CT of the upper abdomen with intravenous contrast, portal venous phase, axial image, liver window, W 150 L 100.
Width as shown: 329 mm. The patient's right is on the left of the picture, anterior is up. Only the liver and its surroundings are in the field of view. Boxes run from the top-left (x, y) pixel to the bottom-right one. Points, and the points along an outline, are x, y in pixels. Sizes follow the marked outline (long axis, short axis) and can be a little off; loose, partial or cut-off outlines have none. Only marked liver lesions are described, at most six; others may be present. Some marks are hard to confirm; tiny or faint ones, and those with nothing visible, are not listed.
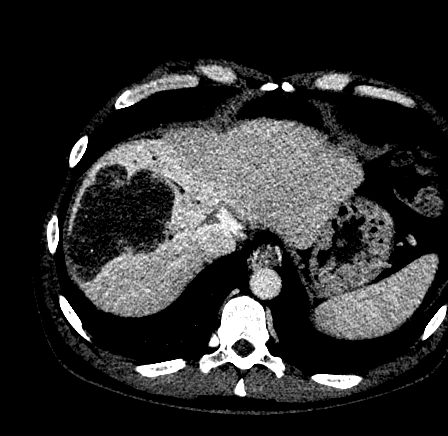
{"findings": "A hypoattenuating mass is seen mostly in the right hepatic lobe; it measures about 9.6 x 7.1 cm on this slice.", "appearance": "It is hypoattenuating to the liver parenchyma by about 95 HU (30 versus 125 HU). It is well defined.", "position": "Its bounding box is (66, 164) to (174, 279).", "impression": "Hypoattenuating mass, 9.6 cm, mostly in the right hepatic lobe."}